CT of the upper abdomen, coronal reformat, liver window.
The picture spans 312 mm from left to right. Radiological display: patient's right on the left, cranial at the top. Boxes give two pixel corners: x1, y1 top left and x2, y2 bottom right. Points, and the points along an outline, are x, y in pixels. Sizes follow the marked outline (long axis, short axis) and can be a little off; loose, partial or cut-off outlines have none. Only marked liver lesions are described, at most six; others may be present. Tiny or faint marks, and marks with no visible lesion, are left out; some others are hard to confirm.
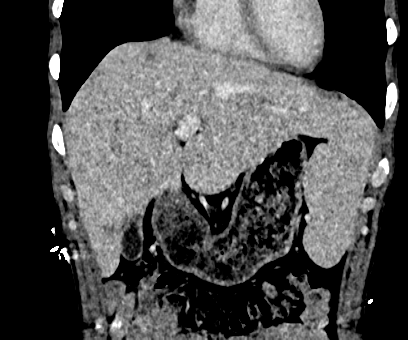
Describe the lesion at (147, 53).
Faintly hypoattenuating lesion in the liver. It measures about 80 HU against about 95 HU in the liver around it.
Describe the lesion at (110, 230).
Hypoattenuating lesion in the right lobe. It measures about 75 HU against about 95 HU in the liver around it.